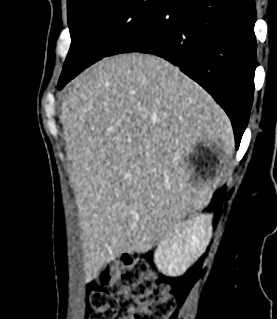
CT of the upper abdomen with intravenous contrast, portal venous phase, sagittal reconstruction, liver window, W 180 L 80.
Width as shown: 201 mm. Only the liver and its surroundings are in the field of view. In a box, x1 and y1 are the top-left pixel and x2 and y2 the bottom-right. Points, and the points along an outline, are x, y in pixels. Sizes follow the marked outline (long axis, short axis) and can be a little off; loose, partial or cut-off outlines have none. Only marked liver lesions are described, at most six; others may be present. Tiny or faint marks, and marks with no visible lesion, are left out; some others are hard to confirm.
On this image: Hypoattenuating mass in the right hepatic lobe, posteriorly, about 3.9 x 3.1 cm. It is hypoattenuating to the liver parenchyma by about 45 HU (50 versus 95 HU). It is partially enhancing, ranging from about 20 to 80 HU. It lies within x1=182 y1=136 x2=224 y2=186.
Impression: Hypoattenuating mass, 3.9 cm, in the right hepatic lobe.